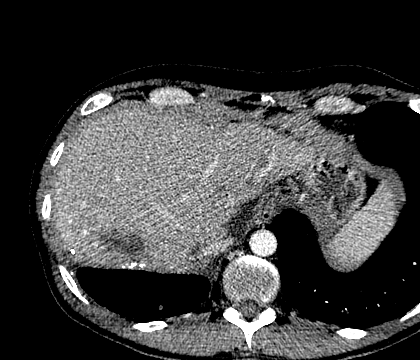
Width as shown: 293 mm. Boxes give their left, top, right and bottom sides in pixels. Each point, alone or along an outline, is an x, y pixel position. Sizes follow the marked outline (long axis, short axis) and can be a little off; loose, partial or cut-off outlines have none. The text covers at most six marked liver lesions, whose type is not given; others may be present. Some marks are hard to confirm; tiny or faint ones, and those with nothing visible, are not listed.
CT of the liver, transverse slice, liver window, W 200 L 70.
{"findings": "This slice shows at least two marked liver lesions. (1) Hypoattenuating lesion, 3.3 x 2.2 cm, in the right hepatic lobe, toward the back, outline (112, 230) (125, 234) (135, 233) (141, 238) (143, 241) (143, 252) (139, 260) (122, 262) (117, 255) (105, 249) (99, 239) (99, 236) (104, 232). (2) Hypoattenuating focal lesion in the liver, at (220, 190). This slice passes near its lower end.", "appearance": "Lesion 1 is hypoattenuating to the liver parenchyma by about 40 HU (45 versus 85 HU).", "impression": "Multiple liver lesions, up to 3.3 cm here."}